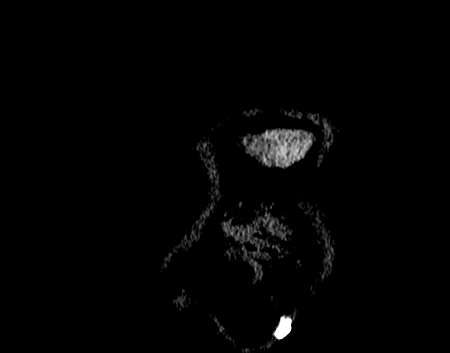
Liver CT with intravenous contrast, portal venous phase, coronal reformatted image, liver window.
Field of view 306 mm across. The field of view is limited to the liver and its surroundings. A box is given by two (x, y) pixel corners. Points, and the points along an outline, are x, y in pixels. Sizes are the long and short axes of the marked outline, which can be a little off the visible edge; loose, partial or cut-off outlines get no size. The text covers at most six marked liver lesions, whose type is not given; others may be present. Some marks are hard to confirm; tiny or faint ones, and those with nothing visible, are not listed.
- Findings: A hypoattenuating focal lesion is seen in the left lobe.
- Position: (261, 144).
- Impression: Hypoattenuating focal lesion in the left lobe on this plane.